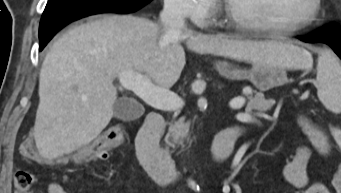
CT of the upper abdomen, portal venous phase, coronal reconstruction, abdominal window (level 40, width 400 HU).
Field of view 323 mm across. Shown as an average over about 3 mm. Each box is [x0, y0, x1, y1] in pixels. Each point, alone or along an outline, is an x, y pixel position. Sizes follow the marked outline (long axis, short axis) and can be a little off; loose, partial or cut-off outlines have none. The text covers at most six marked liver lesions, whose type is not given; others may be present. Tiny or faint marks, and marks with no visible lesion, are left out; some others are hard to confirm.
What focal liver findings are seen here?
This plane shows a hypoattenuating focal lesion in the right lobe, about 8 mm. It is too small to characterize.
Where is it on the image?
Its outline runs through 73,84 76,84 78,87 76,91 73,91 70,89 70,87.